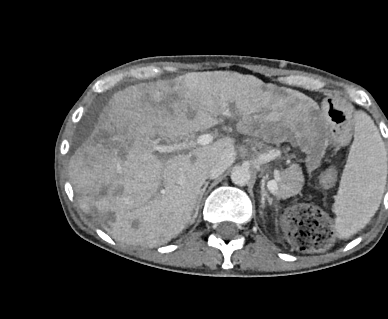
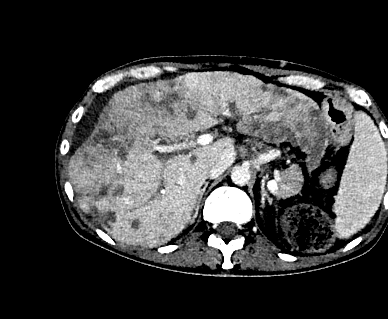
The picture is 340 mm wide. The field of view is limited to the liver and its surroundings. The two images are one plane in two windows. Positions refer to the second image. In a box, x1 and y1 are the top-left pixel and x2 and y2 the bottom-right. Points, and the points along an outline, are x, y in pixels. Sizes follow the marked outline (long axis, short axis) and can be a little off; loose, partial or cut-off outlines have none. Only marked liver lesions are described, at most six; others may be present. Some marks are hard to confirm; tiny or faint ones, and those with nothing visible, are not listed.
Portal venous liver CT, axial image, soft-tissue window, then liver window.
Description: This slice shows 11 marked areas, which belong to seven liver lesions. (1a) Hypoattenuating part in the right liver lobe, at (106, 141). (1b) Lobulated hypoattenuating part in the liver, at (170, 100). (1c) Hypoattenuating, poorly enhancing part, in the right hepatic lobe, at (94, 193). (2a) Hypoattenuating part in the left lobe, at (261, 128). (2b) Hypoattenuating part, in the left lobe, at (316, 148). (1d) 12 by 9 mm hypoattenuating, poorly enhancing part in the liver, outline 187,107 191,107 195,110 195,116 191,119 186,116 185,113. Part 1a's attenuation is about 60 HU; the adjacent liver is about 85 HU. It could be a cluster of lesions or two adjacent lesions that have merged.
Summary: Multiple liver lesions in both lobes. All are hypoattenuating to the liver.